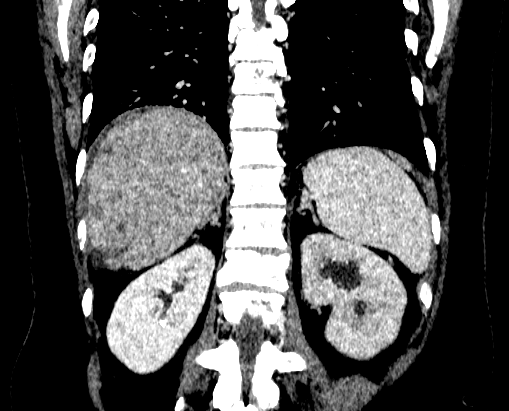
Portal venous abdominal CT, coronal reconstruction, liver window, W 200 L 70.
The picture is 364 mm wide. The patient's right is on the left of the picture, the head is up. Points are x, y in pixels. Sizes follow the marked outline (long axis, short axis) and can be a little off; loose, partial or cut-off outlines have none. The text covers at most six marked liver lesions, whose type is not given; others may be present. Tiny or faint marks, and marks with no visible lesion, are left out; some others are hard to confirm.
- Findings: Three focal liver lesions are marked on this plane. (1) Hypoattenuating focal lesion in the right liver lobe, at (96, 208). (2) 3 mm hypoattenuating lesion in the right lobe, at (107, 149). (3) Hypoattenuating focal lesion in the right lobe, at (120, 228). Lesion 2 is too small to characterize.
- Impression: Three liver lesions in the right lobe on this plane. All are hypoattenuating to the liver.